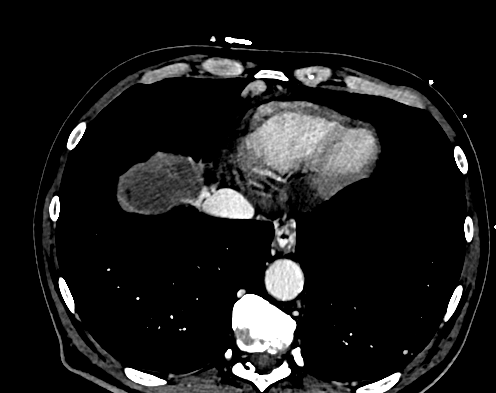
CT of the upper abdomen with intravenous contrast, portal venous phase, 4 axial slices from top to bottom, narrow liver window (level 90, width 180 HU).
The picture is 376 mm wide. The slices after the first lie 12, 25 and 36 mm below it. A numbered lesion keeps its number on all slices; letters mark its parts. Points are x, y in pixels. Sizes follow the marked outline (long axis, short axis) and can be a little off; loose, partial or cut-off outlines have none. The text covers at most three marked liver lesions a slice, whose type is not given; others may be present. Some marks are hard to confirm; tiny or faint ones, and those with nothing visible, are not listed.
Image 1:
(1) This slice shows a poorly enhancing, hypoattenuating mass in the liver. This slice passes near its upper end. Its attenuation is about 40 HU; the adjacent liver is about 100 HU. Location on the image: (156, 188).
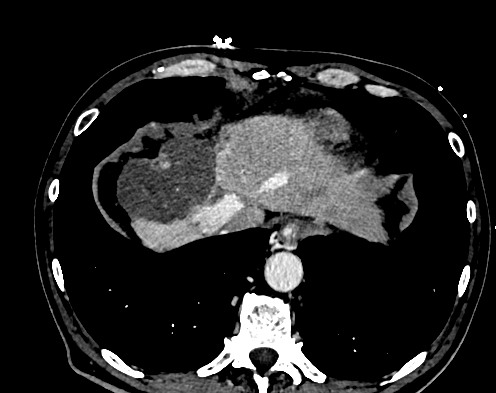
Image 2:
This slice shows two marked liver lesions. (1) Large poorly enhancing, hypoattenuating mass in the liver, at (163, 192). (2) Hypoattenuating focal lesion, in the left lobe, at (309, 191). This slice passes near its upper end. Lesion 1 is hypoattenuating to the liver parenchyma by about 65 HU (50 versus 115 HU).
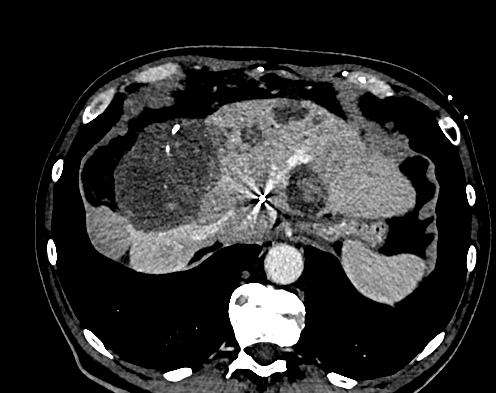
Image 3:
This slice shows five marked liver lesions. (1) Large hypoattenuating, poorly enhancing lesion in the liver, at (160, 185). (2) Hypoattenuating lesion, 39 by 31 mm, in the left hepatic lobe, at (306, 192). (3) Hypoattenuating lesion in the left hepatic lobe, subcapsular, at (294, 107). Lesion 1's attenuation is about 45 HU; the adjacent liver is about 105 HU.
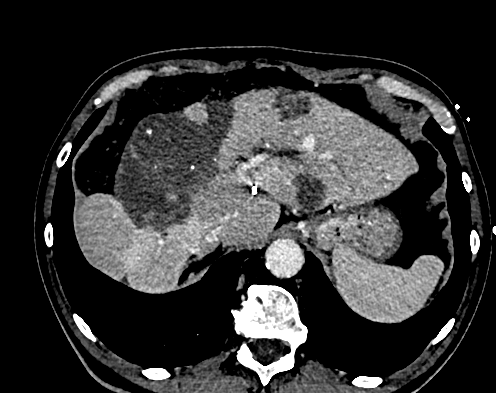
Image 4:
This slice shows three marked liver lesions. (1) 117 by 65 mm hypoattenuating, poorly enhancing lesion in the liver, subcapsular, at (168, 157). (2) Round hypoattenuating focal lesion, 28 by 25 mm, in the left lobe, at (310, 192). (3) Poorly enhancing, hypoattenuating lesion, 28 by 24 mm, in the left liver lobe, abutting the liver capsule, at (291, 104). Lesion 1 is hypoattenuating to the liver parenchyma by about 60 HU (45 versus 105 HU). Its margin is well defined.
Impression: Five marked liver lesions are seen on these slices in both lobes.